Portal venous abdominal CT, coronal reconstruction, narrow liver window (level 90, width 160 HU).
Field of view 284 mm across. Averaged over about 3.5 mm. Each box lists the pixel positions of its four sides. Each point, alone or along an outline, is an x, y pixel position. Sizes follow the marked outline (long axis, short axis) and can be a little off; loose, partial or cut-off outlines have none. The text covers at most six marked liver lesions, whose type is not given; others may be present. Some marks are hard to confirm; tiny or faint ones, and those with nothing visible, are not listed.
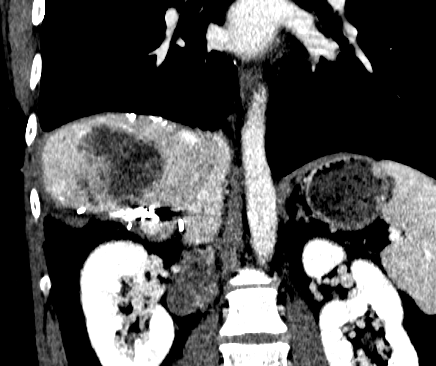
Description: This plane shows a hypoattenuating lesion in the right hepatic lobe. It is hypoattenuating to the liver parenchyma by about 60 HU (55 versus 115 HU). It enhances only in part, measuring from about 30 to 100 HU. Location on the image: (125, 167).
Summary: Hypoattenuating lesion in the right hepatic lobe on this plane.